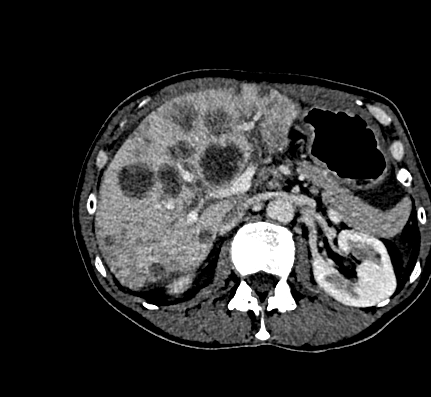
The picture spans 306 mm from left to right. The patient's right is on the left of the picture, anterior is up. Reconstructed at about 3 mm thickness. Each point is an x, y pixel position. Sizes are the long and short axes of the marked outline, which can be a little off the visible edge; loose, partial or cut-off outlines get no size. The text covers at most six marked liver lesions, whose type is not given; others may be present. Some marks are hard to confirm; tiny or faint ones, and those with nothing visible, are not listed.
Portal venous abdominal CT, transverse slice, liver window, W 150 L 80.
- Findings: This slice shows seven marked areas, which belong to five liver lesions. (1a) Poorly enhancing, hypoattenuating part mostly in the right hepatic lobe, 60 by 27 mm overall, at (137, 180). (1b) 34 by 31 mm round hypoattenuating, poorly enhancing part in the liver, at (219, 163). (1c) Hypoattenuating, poorly enhancing part, 46 by 20 mm overall, in the liver, at (184, 116). (2) 13 by 11 mm rounded poorly enhancing, hypoattenuating focal lesion in the right lobe, posteriorly, at (157, 270). (3) Hypoattenuating, poorly enhancing focal lesion, 10 by 10 mm, in the liver, at (205, 236). (4) 9 mm hypoattenuating lesion in the left lobe, at (264, 91).
- Appearance: Part 1a measures about 45 HU against about 95 HU in the liver around it. Its outline is notched, as when neighboring lesions touch.
- Impression: Multiple liver lesions in both lobes, up to 6.0 cm here. All are hypoattenuating to the liver.